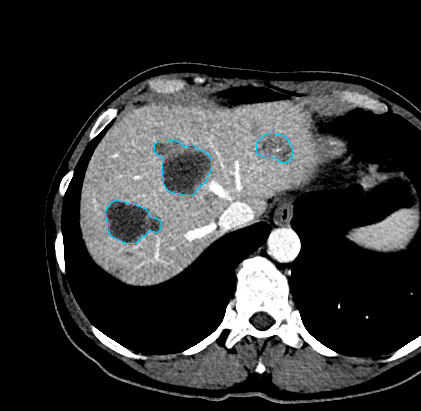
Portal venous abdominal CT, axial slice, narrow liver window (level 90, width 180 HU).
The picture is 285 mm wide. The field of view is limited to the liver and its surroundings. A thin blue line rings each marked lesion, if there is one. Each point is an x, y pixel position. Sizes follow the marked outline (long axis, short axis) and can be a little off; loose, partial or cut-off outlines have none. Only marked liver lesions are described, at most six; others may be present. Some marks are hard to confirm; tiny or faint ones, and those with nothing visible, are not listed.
- Findings: This slice shows three marked liver lesions. (1) 42 by 36 mm poorly enhancing, hypoattenuating mass in the liver, at (185, 168). (2) Oval hypoattenuating, poorly enhancing mass lesion, 38 by 26 mm, in the right lobe, at (127, 222). (3) 25 by 16 mm oval hypoattenuating lesion in the left liver lobe, at (271, 145).
- Appearance: Lesion 1's attenuation is about 45 HU; the adjacent liver is about 115 HU.
- Impression: Three liver lesions in both lobes, the largest 4.2 cm on this slice. All are hypoattenuating to the liver.